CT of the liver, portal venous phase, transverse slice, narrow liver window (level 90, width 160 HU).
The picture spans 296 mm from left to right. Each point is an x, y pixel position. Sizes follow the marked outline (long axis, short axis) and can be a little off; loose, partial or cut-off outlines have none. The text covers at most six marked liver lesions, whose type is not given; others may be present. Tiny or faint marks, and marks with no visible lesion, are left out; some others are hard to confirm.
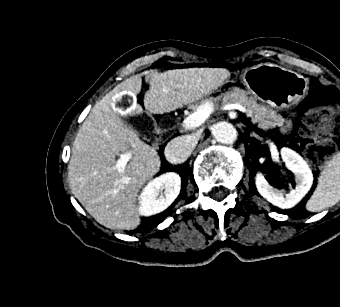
FINDINGS: A poorly enhancing, hypoattenuating lesion is seen in the right lobe, toward the front. It is hypoattenuating to the liver parenchyma by about 65 HU (50 versus 115 HU). Its margin is well defined. Location on the image: (124, 102).
Impression: Poorly enhancing, hypoattenuating lesion in the right lobe on this slice.